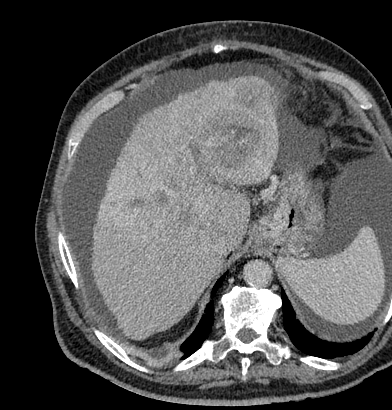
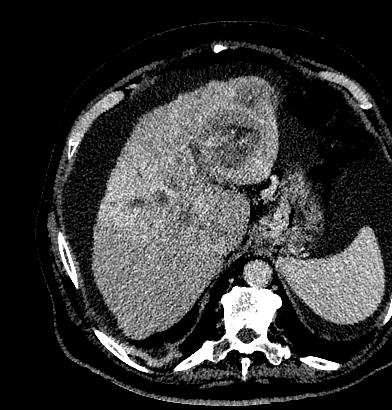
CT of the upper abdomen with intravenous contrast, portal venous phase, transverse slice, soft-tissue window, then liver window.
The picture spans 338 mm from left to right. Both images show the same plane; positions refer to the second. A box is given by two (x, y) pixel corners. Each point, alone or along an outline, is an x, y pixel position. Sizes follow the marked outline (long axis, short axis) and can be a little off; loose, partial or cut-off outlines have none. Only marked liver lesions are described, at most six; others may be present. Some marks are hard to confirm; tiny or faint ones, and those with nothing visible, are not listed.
Findings: Three focal liver lesions are marked on this slice. (1) Large hypoattenuating lesion, in the left liver lobe, at (232, 139). (2) Lesion in the liver, at (182, 220). (3) Hypoattenuating lesion in the right hepatic lobe, at (160, 201). Lesion 1 measures about 65 HU against about 85 HU in the liver around it.
Impression: Multiple liver lesions in both lobes.